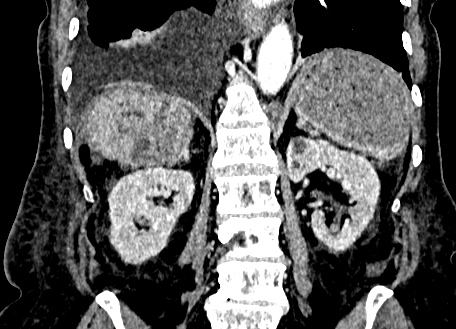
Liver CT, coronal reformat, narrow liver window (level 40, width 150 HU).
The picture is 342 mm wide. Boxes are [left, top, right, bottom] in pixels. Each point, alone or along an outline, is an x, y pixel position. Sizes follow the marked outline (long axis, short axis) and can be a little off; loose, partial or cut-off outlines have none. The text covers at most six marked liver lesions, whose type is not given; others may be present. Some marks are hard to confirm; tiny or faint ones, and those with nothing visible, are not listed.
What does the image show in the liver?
A heterogeneous lesion is seen in the right liver lobe.
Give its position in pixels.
Location on the image: (159, 134).